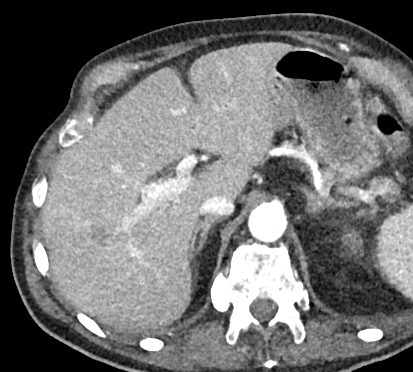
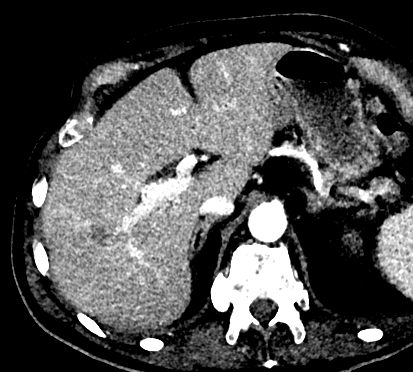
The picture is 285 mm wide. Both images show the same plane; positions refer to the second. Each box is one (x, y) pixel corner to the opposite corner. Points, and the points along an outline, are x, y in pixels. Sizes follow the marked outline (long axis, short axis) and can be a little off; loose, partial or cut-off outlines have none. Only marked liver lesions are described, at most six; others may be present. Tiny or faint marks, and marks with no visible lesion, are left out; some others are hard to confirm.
CT of the liver, axial slice, soft-tissue window, then liver window.
This slice shows a hypoattenuating lesion in the right hepatic lobe, about 12 x 10 mm. Its attenuation is about 75 HU; the adjacent liver is about 115 HU. Its bounding box is (91, 227) to (106, 243).